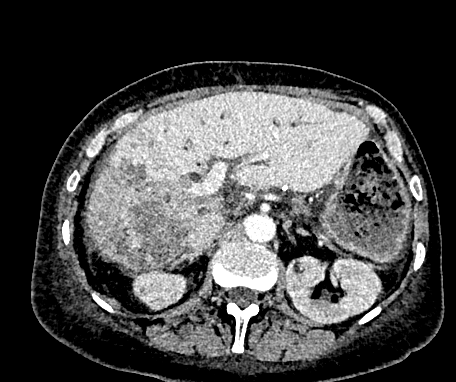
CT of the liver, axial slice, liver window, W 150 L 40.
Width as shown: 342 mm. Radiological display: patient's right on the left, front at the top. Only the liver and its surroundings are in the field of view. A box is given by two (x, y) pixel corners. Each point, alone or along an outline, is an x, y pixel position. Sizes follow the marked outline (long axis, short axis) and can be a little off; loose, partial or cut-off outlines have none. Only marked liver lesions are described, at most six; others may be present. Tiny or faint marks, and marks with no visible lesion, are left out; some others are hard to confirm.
{"findings": "Large hypoattenuating mass mostly in the right hepatic lobe.", "appearance": "Its attenuation is about 50 HU; the adjacent liver is about 70 HU. Its outline is notched, as when neighboring lesions touch.", "position": "It lies at (160, 230).", "impression": "Large hypoattenuating mass mostly in the right hepatic lobe on this slice."}